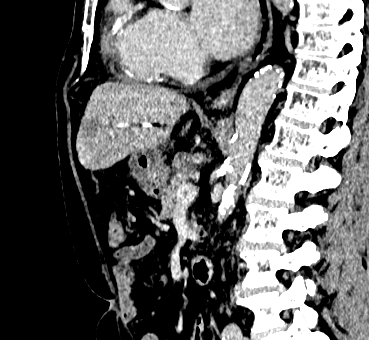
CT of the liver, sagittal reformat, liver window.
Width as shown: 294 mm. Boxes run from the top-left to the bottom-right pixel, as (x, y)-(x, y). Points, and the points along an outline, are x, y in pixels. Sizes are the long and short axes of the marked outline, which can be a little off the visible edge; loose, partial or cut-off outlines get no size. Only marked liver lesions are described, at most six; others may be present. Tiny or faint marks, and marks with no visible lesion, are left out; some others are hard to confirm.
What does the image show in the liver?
There is a hypoattenuating lesion in the left liver lobe, measuring about 16 x 13 mm.
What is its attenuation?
Its attenuation is about 50 HU; the adjacent liver is about 75 HU.
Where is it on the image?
Its outline runs through (92, 117) (99, 119) (100, 127) (95, 132) (91, 133) (90, 135) (87, 135) (83, 131) (83, 123) (85, 119).